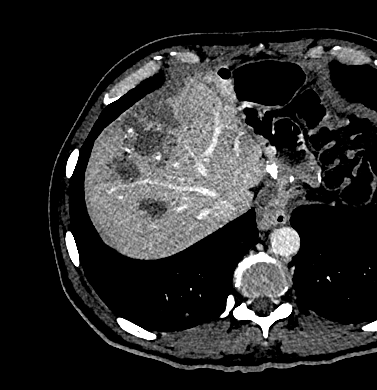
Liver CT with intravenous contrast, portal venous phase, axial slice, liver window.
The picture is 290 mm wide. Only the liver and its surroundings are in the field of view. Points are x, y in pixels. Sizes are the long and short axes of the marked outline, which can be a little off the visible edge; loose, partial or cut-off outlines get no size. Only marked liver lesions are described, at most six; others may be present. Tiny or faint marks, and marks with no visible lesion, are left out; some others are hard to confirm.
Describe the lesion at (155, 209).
Oval poorly enhancing, hypoattenuating lesion in the right liver lobe, about 22 by 15 mm. It is hypoattenuating to the liver parenchyma by about 60 HU (55 versus 115 HU). It is well defined.
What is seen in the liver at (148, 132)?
Large lobulated hypoattenuating mass lesion mainly in the right lobe. Its attenuation is about 70 HU; the adjacent liver is about 110 HU. It enhances unevenly, from about 45 to 115 HU. Its outline is notched, as when neighboring lesions touch.